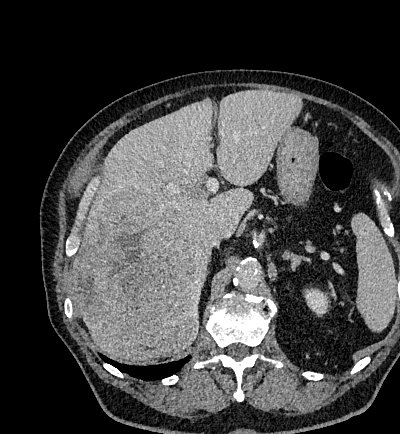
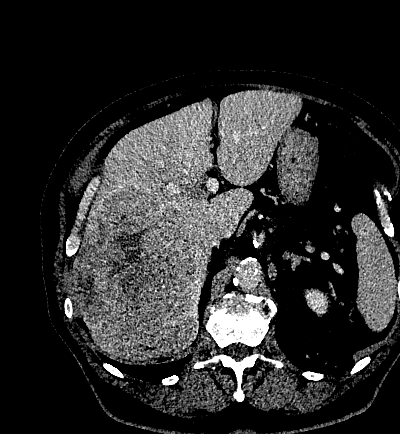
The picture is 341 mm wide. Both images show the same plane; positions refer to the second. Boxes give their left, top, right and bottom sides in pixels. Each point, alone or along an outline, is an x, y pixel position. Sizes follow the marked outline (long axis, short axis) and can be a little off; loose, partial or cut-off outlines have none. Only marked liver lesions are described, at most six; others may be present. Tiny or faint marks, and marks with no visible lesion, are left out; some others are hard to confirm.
CT of the upper abdomen with intravenous contrast, portal venous phase, axial image, shown in an abdominal window and a narrow liver window.
On this image: A hypoattenuating mass lesion is seen mainly in the right lobe, subcapsular; it measures about 152 x 102 mm on this slice. It measures about 75 HU against about 95 HU in the liver around it. Its bounding box is left=73, top=188, right=196, bottom=364.
Conclusion: Hypoattenuating mass lesion mainly in the right lobe, 15.2 cm on this slice.